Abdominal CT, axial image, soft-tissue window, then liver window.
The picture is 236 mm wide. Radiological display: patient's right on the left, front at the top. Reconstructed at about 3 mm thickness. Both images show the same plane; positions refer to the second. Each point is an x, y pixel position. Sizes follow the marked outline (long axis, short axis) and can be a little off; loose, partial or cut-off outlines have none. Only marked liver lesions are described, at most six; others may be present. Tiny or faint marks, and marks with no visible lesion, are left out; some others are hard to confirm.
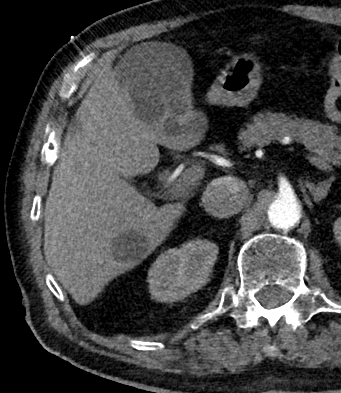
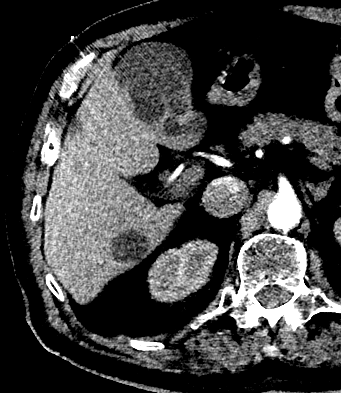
{"findings": "Three focal liver lesions are marked on this slice. (1) Lobulated hypoattenuating lesion in the liver, 7.8 x 5.8 cm overall, at (156, 75). (2) Rounded hypoattenuating lesion, in the right hepatic lobe, abutting the liver capsule, at (128, 246). It is larger on the slices below. (3) 1.1 x 0.9 cm hypoattenuating focal lesion in the right liver lobe, anteriorly, abutting the liver capsule, at (75, 126).", "appearance": "Lesion 1's attenuation is about 10 HU; the adjacent liver is about 45 HU. It could be a cluster of lesions or two adjacent lesions that have merged.", "impression": "Multiple liver lesions, up to 7.8 cm here. All are hypoattenuating to the liver."}